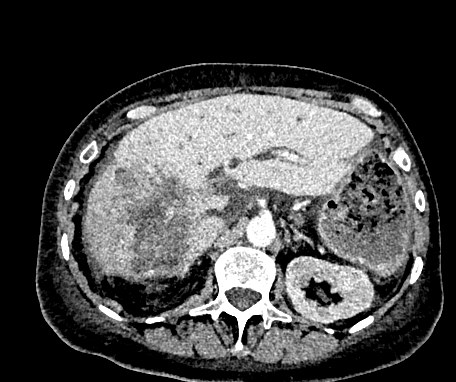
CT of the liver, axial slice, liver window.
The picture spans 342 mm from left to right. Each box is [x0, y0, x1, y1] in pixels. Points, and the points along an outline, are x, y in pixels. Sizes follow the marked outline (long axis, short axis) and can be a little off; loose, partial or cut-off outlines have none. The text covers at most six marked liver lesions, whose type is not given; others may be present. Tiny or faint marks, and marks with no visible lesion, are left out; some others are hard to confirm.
Findings: A hypoattenuating lesion is seen mainly in the right lobe; it measures about 89 by 60 mm on this slice. Its attenuation is about 45 HU; the adjacent liver is about 70 HU. It lies within [115, 164, 194, 275].
Summary: Hypoattenuating lesion, 8.9 cm, mainly in the right lobe.